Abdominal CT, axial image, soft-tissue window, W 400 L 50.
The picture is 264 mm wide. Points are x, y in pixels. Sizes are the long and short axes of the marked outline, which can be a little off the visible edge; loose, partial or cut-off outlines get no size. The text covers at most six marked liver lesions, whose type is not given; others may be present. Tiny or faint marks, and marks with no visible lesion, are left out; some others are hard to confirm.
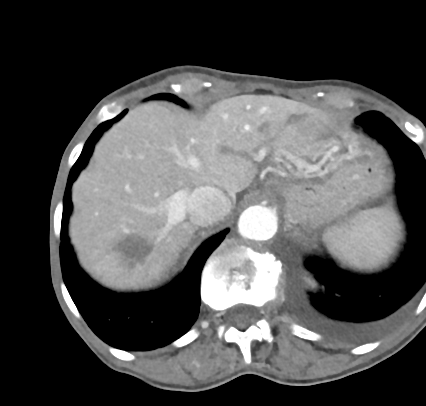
Description: Two focal liver lesions are marked on this slice. (1) Round hypoattenuating lesion, 24 by 21 mm, in the right hepatic lobe, posteriorly, at (132, 250). (2) Hypoattenuating focal lesion in the left lobe, at (265, 127). It is larger on the slices above. Lesion 1's attenuation is about 50 HU; the adjacent liver is about 115 HU.
IMPRESSION: Multiple liver lesions in both lobes, up to 2.4 cm here.